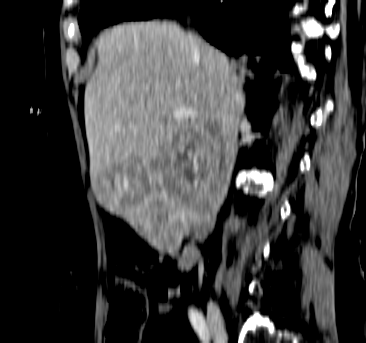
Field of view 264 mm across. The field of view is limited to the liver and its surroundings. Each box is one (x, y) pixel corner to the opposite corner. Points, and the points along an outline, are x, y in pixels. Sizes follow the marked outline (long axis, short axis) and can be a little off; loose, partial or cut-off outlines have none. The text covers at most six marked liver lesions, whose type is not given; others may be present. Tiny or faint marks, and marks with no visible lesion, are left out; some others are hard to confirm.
Liver CT, sagittal reformat, liver window.
Large faintly hypoattenuating lesion in the liver. Its attenuation is about 80 HU; the adjacent liver is about 95 HU. It may consist of adjoining lesions. Location on the image: (191, 168).